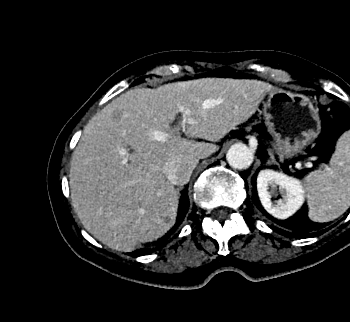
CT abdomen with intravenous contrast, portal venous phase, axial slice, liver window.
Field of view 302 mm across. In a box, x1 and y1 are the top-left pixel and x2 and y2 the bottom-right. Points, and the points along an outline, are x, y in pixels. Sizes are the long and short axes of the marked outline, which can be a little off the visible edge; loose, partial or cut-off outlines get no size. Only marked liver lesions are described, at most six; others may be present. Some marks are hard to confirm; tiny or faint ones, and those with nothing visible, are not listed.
Description: This slice shows two marked liver lesions. (1) Hypoattenuating focal lesion, 9 mm, in the right hepatic lobe, toward the front, within x1=112 y1=110 x2=121 y2=119. (2) Hypoattenuating lesion, in the right hepatic lobe, toward the back, at (167, 219). At this size, lesion 1 is too small to characterize.
Impression: Multiple liver lesions in the right lobe, up to 9 mm here.